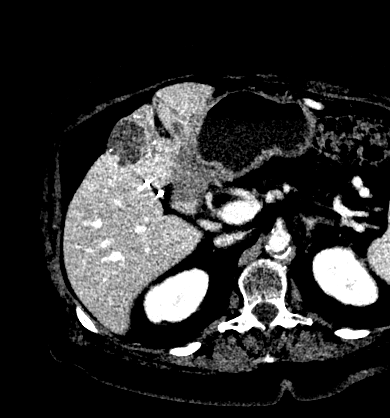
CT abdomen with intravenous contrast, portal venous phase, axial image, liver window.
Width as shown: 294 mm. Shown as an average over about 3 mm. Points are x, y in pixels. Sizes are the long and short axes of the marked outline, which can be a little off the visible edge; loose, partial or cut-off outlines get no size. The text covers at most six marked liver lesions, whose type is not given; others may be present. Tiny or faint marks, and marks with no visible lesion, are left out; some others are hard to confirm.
FINDINGS: This slice shows a hypoattenuating, poorly enhancing mass in the right liver lobe, anteriorly, subcapsular, about 3.6 x 2.9 cm. Its attenuation is about 50 HU; the adjacent liver is about 120 HU. Its margin is well defined.
Impression: Hypoattenuating, poorly enhancing mass in the right liver lobe, 3.6 cm on this slice.